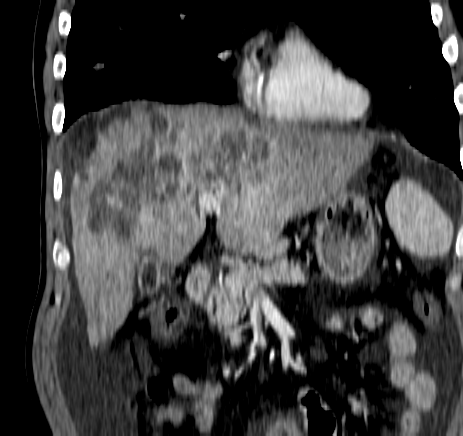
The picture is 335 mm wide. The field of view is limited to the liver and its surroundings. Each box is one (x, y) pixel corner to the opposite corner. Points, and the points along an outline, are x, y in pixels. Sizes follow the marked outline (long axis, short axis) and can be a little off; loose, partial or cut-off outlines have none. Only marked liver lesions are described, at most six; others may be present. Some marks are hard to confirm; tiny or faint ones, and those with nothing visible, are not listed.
CT abdomen, coronal reformat, liver window, W 200 L 70.
On this image: This plane shows three marked areas, which belong to two liver lesions. (1a) Large lobulated hypoattenuating part mainly in the right lobe, at (144, 172). (1b) Hypoattenuating part, 6.2 x 4.8 cm, mainly in the left lobe, within (188, 125) to (268, 193). (2) Hypoattenuating lesion, 1.0 x 0.8 cm, in the right liver lobe, within (78, 170) to (88, 182). Part 1a's attenuation is about 45 HU; the adjacent liver is about 75 HU. It could be a cluster of lesions or two adjacent lesions that have merged.
Impression: Multiple liver lesions in both lobes. All are hypoattenuating to the liver.